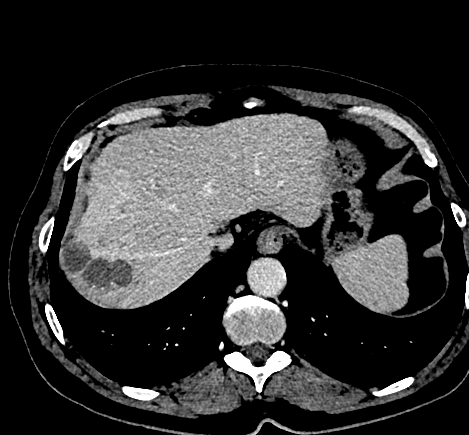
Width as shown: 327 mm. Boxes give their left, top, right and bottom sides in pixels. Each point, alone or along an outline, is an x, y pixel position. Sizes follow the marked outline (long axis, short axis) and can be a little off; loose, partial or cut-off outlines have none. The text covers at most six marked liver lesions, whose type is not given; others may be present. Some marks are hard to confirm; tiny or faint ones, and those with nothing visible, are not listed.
CT of the upper abdomen with intravenous contrast, portal venous phase, transverse slice, narrow liver window (level 70, width 180 HU).
A lobulated poorly enhancing, hypoattenuating lesion is seen in the right hepatic lobe; it measures about 53 x 23 mm overall on this slice. It measures about 40 HU against about 90 HU in the liver around it. It could be a cluster of lesions or two adjacent lesions that have merged. Its outline runs through (71, 242) (80, 242) (84, 244) (87, 247) (92, 259) (100, 258) (110, 262) (118, 260) (126, 262) (132, 269) (131, 281) (126, 285) (114, 286) (107, 289) (96, 289) (89, 286) (79, 272) (69, 271) (62, 263) (63, 248).